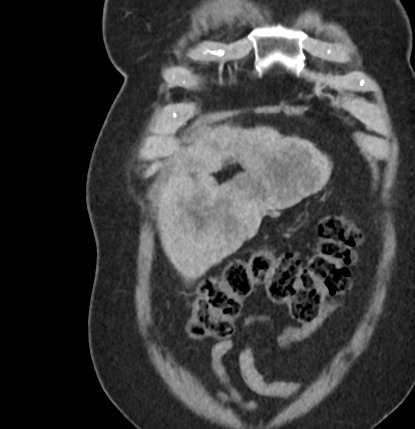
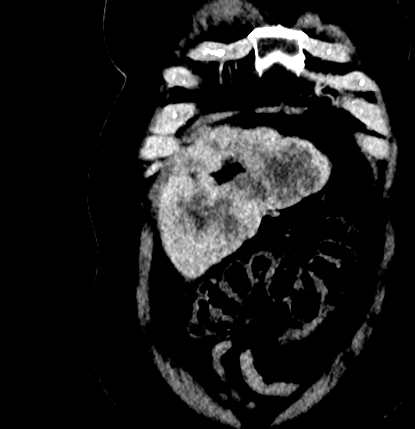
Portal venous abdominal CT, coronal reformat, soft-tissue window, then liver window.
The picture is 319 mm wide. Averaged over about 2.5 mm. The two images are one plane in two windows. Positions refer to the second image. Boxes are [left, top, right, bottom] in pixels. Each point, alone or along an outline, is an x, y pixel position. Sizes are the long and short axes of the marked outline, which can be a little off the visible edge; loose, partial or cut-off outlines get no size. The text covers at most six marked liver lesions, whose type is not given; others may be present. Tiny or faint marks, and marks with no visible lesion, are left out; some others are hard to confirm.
On this image: This plane shows two marked areas that join into one lesion outside it. (1a) Large hypoattenuating part in the left hepatic lobe, at (276, 174). (1b) Hypoattenuating part in the left lobe, at (199, 164). Part 1a's attenuation is about 60 HU; the adjacent liver is about 95 HU. It enhances only in part, measuring from about 30 to 95 HU. Its outline is notched, as when neighboring lesions touch.